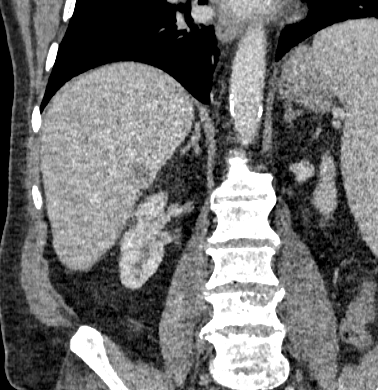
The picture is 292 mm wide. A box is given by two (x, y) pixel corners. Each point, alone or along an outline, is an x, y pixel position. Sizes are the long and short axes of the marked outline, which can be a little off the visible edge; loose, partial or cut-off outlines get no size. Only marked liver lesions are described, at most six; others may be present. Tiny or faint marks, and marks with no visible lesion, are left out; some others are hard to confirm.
Liver CT, portal venous phase, coronal reconstruction, soft-tissue window.
On this image: Round hypoattenuating, poorly enhancing focal lesion in the right liver lobe, about 19 by 18 mm. It is hypoattenuating to the liver parenchyma by about 50 HU (55 versus 105 HU). Outline: (134, 163) (142, 163) (148, 165) (150, 168) (151, 174) (147, 183) (141, 185) (131, 183) (128, 177) (128, 171) (131, 165).
IMPRESSION: Round hypoattenuating, poorly enhancing focal lesion in the right liver lobe, up to 1.9 cm here.